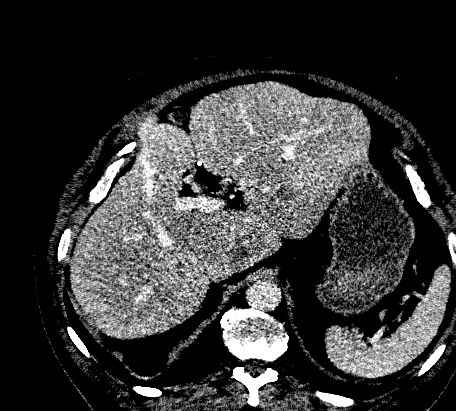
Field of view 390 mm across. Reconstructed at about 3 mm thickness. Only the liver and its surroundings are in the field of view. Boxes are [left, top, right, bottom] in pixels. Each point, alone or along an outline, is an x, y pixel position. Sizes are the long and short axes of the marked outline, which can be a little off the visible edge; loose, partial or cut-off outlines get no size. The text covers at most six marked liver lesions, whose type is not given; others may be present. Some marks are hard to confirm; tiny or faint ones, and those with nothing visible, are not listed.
CT of the liver with intravenous contrast, portal venous phase, axial slice, narrow liver window (level 80, width 150 HU).
{"findings": "Two marked liver lesions are seen on this slice. (1) 21 by 18 mm rounded poorly enhancing, hypoattenuating focal lesion in the liver, within [229, 244, 249, 268]. (2) Hypoattenuating, poorly enhancing focal lesion, in the right liver lobe, posteriorly, at (179, 267). This slice passes near its upper end.", "appearance": "Lesion 1 is hypoattenuating to the liver parenchyma by about 30 HU (50 versus 80 HU).", "impression": "Two liver lesions on this slice."}